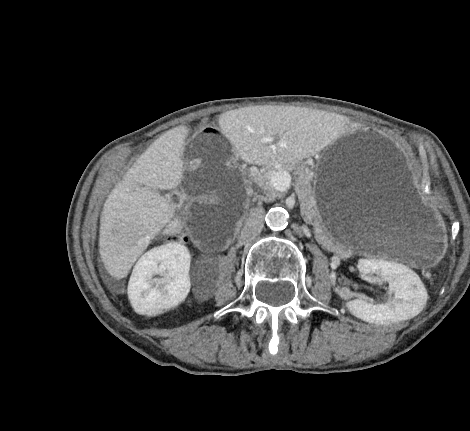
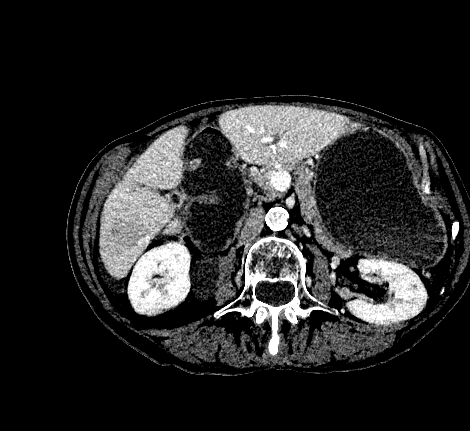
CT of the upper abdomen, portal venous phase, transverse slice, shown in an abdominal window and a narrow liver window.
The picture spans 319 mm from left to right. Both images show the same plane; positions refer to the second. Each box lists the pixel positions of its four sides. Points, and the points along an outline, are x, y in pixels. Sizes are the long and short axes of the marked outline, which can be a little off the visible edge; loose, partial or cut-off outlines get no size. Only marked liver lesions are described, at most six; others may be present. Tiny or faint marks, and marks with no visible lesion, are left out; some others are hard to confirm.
Description: This slice shows a mildly hypoattenuating lesion in the right hepatic lobe. This slice passes near its lower end. It measures about 95 HU against about 110 HU in the liver around it. Location on the image: (126, 233).
Summary: Mildly hypoattenuating lesion in the right hepatic lobe.